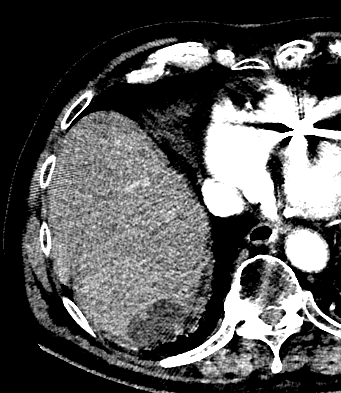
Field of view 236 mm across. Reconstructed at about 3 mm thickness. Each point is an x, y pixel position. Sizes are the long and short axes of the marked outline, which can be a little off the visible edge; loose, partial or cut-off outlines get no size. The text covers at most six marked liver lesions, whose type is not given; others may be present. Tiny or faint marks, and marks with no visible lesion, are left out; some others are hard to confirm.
Liver CT, axial image, liver window, W 150 L 40.
This slice shows a hypoattenuating focal lesion in the right hepatic lobe, posteriorly. It measures about 15 HU against about 45 HU in the liver around it. It lies at (156, 323).